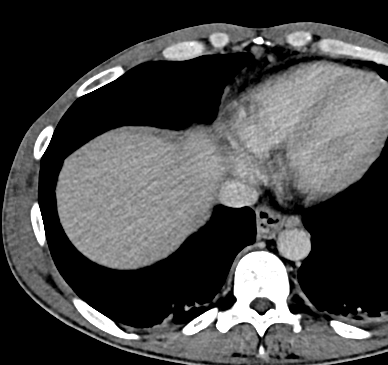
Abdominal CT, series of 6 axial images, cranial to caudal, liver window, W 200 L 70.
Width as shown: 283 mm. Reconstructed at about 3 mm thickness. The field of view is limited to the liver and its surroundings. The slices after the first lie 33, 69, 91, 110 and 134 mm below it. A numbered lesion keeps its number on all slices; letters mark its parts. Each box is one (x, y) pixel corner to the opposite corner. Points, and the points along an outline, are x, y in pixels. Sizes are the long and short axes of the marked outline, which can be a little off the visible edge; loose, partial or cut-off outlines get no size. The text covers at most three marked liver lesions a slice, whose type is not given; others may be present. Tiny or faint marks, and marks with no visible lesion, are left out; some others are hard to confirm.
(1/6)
No marked lesion here.
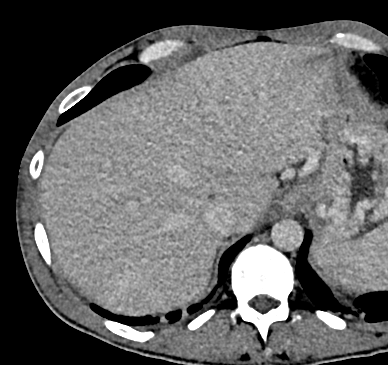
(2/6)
(1) There is a hypoattenuating lesion in the liver, measuring about 4 mm. At this size it is too small to characterize. Position: (209, 195) to (213, 198).
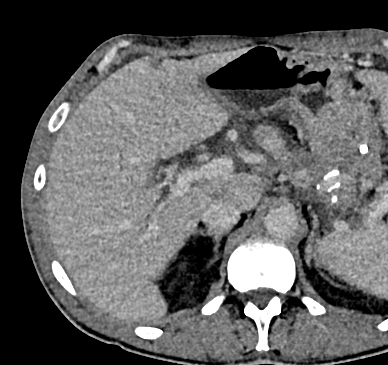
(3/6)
(2) There is a hypoattenuating lesion in the liver, measuring about 7 mm. It is too small to characterize. Position: (151, 59) to (159, 67).
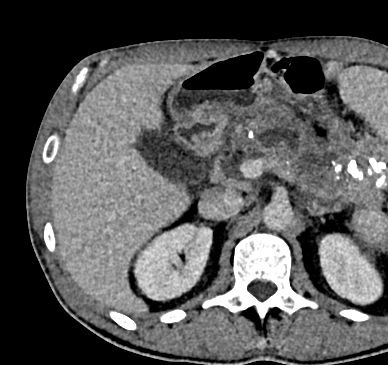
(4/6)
No marked lesion here.
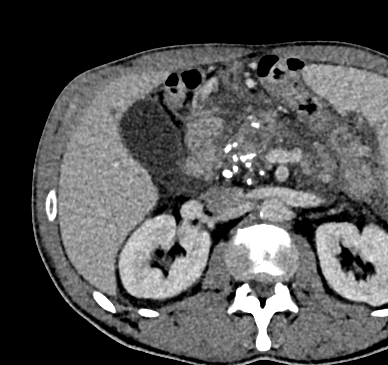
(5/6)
(3) There is a hypoattenuating lesion in the right lobe, anteriorly, measuring about 6 mm. At this size it is too small to characterize. Location on the image: (110, 108) to (117, 115).
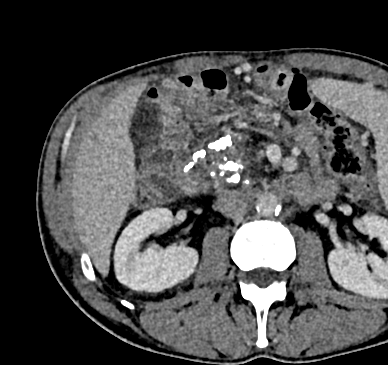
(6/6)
(4) This slice shows a hypoattenuating lesion in the right lobe, about 4 mm. It is too small to characterize. Location on the image: (92, 135) to (96, 139).
Conclusion: Four marked liver lesions are seen on these slices.